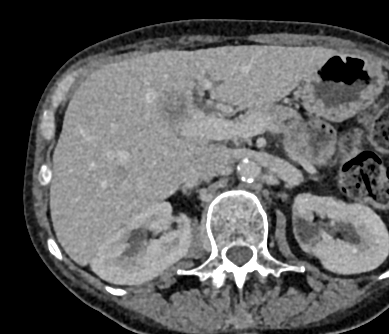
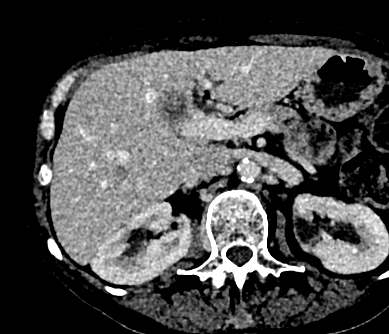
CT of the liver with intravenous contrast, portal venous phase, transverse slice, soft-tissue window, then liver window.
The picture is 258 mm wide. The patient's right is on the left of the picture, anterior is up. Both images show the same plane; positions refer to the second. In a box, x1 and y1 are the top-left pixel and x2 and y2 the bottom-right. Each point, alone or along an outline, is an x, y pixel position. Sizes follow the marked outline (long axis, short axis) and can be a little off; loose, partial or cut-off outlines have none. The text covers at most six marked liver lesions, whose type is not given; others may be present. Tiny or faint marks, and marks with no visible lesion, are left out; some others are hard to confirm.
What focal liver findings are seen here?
Two marked liver lesions are seen on this slice. (1) 23 by 22 mm hypoattenuating focal lesion in the liver, within x1=157 y1=90 x2=188 y2=123. (2) 9 mm hypoattenuating lesion in the right lobe, within x1=115 y1=166 x2=127 y2=178.
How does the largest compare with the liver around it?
Lesion 1's attenuation is about 60 HU; the adjacent liver is about 100 HU.